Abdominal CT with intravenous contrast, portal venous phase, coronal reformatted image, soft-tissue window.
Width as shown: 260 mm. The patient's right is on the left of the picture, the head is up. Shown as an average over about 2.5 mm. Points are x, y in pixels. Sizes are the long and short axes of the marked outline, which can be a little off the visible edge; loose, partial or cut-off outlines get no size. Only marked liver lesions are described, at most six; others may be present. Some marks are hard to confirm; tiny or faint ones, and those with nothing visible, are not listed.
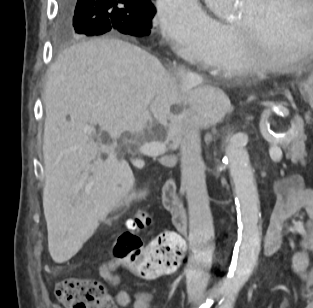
On this image: Three marked liver lesions are seen on this plane. (1) Oval hypoattenuating lesion, 1.1 x 0.9 cm, in the liver, at (175, 108). (2) 0.6 cm hypoattenuating focal lesion in the right lobe, at (104, 156). (3) Hypoattenuating lesion, 0.7 x 0.5 cm, in the right liver lobe, at (67, 117). Lesions 2 and 3 are too small to characterize. Lesion 1 is hypoattenuating to the liver parenchyma by about 80 HU (15 versus 95 HU). It is well defined.
Summary: Three liver lesions, the largest 1.1 cm on this plane. All are hypoattenuating to the liver.